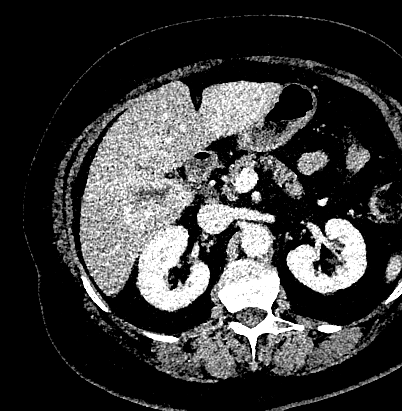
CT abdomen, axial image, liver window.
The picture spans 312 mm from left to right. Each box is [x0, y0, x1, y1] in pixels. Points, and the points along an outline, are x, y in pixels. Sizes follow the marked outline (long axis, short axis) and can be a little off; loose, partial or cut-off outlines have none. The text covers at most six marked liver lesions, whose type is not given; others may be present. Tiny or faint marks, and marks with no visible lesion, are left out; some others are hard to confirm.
A hypoattenuating focal lesion is seen in the right hepatic lobe; it measures about 2.5 x 1.1 cm on this slice. It measures about 25 HU against about 80 HU in the liver around it. Its edge follows 165,187 168,188 168,193 166,197 161,201 142,200 138,198 138,194 141,190 160,189.